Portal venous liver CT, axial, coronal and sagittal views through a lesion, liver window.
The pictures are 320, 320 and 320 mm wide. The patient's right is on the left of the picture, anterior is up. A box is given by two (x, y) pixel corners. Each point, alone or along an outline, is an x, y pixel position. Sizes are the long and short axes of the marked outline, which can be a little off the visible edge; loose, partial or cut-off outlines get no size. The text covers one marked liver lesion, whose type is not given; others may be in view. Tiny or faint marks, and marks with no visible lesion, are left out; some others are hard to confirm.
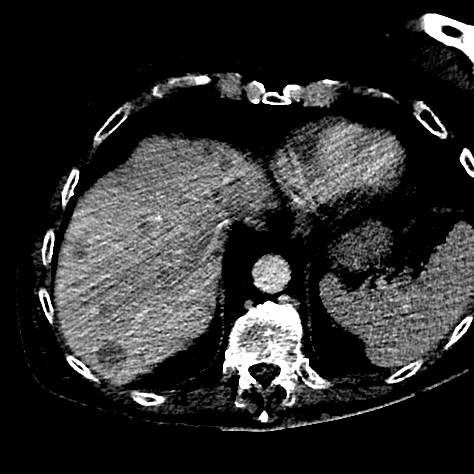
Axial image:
This slice shows a rounded hypoattenuating lesion in the right liver lobe, posteriorly, about 2.1 x 2.0 cm. It is hypoattenuating to the liver parenchyma by about 35 HU (80 versus 115 HU). Outline: (107, 341) (117, 343) (124, 349) (125, 352) (125, 359) (111, 371) (103, 370) (100, 367) (97, 359) (97, 351).
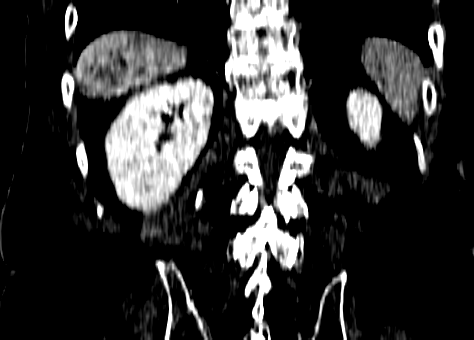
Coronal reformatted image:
Position: (111, 72).
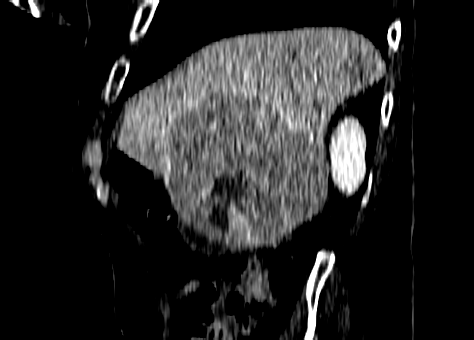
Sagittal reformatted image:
2.5 x 1.8 cm. Outline: (352, 52) (354, 52) (355, 55) (360, 55) (360, 58) (364, 59) (365, 66) (368, 67) (368, 80) (365, 81) (365, 84) (358, 84) (357, 88) (352, 88) (349, 81) (345, 80) (342, 69) (345, 59) (348, 59).
Summary: Rounded hypoattenuating lesion in the right liver lobe.